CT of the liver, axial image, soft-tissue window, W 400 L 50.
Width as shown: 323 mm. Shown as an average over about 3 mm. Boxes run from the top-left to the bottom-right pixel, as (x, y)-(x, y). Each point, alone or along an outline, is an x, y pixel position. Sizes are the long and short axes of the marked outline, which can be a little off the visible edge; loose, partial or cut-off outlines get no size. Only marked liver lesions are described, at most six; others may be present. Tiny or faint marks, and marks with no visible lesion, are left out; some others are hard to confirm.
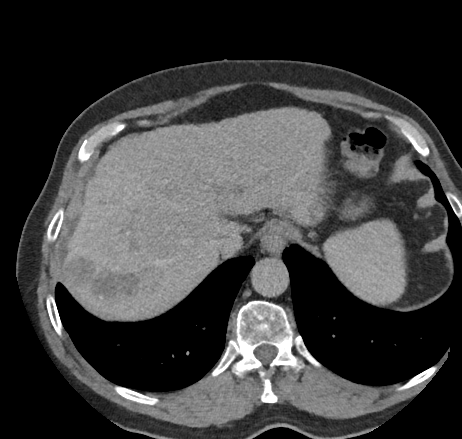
FINDINGS: A hypoattenuating mass lesion is seen in the right hepatic lobe, toward the back; it measures about 55 by 21 mm overall on this slice. It measures about 55 HU against about 85 HU in the liver around it. Its outline is notched, as when neighboring lesions touch. Outline: (74, 257) (84, 257) (90, 260) (97, 272) (131, 272) (135, 274) (139, 279) (137, 290) (130, 295) (122, 295) (112, 299) (96, 297) (92, 293) (88, 284) (75, 285) (66, 280) (64, 277) (63, 266) (68, 260).
Summary: Hypoattenuating mass lesion in the right hepatic lobe, up to 5.5 cm here.